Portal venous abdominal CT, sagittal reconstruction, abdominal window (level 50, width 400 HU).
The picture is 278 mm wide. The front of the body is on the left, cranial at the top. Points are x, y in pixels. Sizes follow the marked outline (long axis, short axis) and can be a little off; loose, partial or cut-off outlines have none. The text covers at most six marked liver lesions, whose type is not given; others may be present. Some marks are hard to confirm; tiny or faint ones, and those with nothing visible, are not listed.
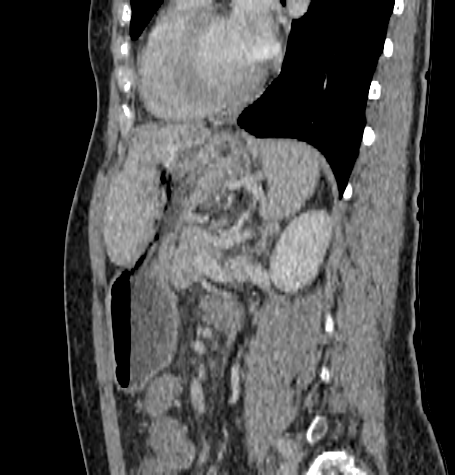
Findings: There is a hypoattenuating focal lesion in the left liver lobe. It is hypoattenuating to the liver parenchyma by about 25 HU (65 versus 90 HU). It lies at (147, 193).
Impression: Hypoattenuating focal lesion in the left liver lobe.